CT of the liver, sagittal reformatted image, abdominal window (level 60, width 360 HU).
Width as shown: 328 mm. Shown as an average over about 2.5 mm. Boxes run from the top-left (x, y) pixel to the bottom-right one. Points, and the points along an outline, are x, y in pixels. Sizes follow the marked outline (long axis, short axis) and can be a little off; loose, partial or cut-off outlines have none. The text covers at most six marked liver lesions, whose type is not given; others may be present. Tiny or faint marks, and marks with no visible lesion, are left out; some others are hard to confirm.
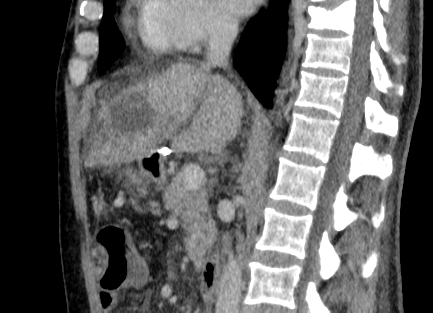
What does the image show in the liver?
Hypoattenuating mass in the left lobe, about 3.8 x 3.5 cm.
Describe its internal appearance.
It is hypoattenuating to the liver parenchyma by about 50 HU (25 versus 75 HU).
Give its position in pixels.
Outline: 127,91 143,92 153,111 152,123 151,126 143,132 135,132 130,136 117,135 111,127 109,107 113,100 123,92.